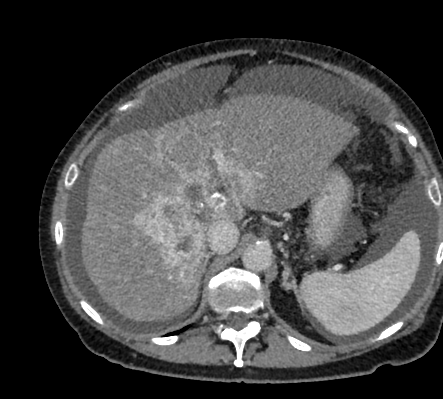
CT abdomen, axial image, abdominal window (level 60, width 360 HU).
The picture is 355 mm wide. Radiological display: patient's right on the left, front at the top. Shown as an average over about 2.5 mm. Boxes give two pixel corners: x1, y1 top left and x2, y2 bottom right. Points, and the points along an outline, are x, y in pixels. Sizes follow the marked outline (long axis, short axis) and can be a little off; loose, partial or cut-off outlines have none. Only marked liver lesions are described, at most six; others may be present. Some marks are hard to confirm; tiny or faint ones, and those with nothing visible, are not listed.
Description: Large lobulated heterogeneous mass in the liver. It is heterogeneous, ranging from about 35 to 135 HU. It may consist of adjoining lesions. It lies at (176, 227).
Summary: Large lobulated heterogeneous mass in the liver on this slice.